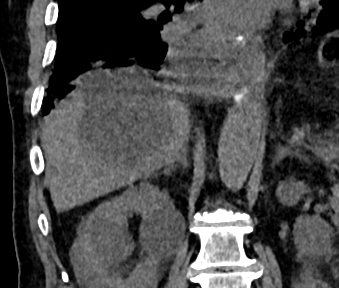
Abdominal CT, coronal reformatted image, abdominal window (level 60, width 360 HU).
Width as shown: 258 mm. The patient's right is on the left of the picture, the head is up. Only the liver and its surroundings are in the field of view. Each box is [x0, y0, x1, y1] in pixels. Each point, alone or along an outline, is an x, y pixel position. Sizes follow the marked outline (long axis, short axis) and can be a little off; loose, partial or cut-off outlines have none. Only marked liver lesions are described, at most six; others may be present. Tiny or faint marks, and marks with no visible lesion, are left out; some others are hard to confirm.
{"findings": "There is a round lesion in the right lobe, subcapsular, measuring about 83 x 74 mm.", "position": "Its edge follows 114,68 140,68 146,72 150,81 164,92 164,103 171,118 172,132 169,140 159,152 147,158 138,169 127,170 108,166 88,152 77,139 77,122 83,111 84,84 82,79 89,72 107,71.", "impression": "Round lesion, 8.3 cm, in the right lobe."}